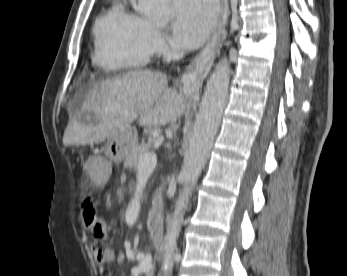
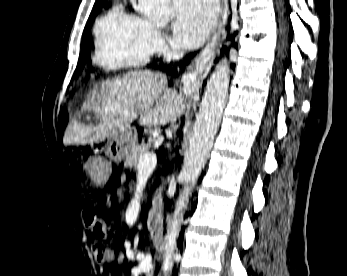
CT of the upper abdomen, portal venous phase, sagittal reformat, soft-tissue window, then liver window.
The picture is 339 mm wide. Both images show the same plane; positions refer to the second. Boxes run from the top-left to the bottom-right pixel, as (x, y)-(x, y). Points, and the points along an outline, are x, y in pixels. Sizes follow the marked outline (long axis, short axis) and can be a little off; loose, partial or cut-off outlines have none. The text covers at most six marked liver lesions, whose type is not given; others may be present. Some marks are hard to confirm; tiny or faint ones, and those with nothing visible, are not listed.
Description: An oval hypoattenuating, poorly enhancing lesion is seen in the left liver lobe; it measures about 23 x 16 mm on this plane. Its attenuation is about 35 HU; the adjacent liver is about 80 HU. Its edge follows (85, 109) (89, 109) (90, 111) (95, 111) (96, 113) (99, 113) (101, 117) (101, 122) (99, 124) (97, 124) (96, 126) (89, 126) (88, 124) (84, 124) (83, 122) (80, 122) (79, 117) (82, 111) (84, 111).
Summary: Oval hypoattenuating, poorly enhancing lesion in the left liver lobe, up to 2.3 cm here.